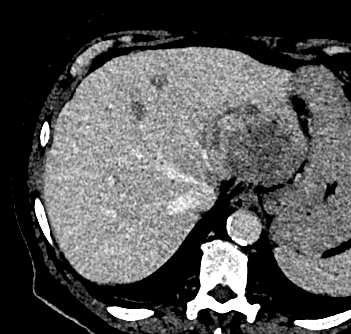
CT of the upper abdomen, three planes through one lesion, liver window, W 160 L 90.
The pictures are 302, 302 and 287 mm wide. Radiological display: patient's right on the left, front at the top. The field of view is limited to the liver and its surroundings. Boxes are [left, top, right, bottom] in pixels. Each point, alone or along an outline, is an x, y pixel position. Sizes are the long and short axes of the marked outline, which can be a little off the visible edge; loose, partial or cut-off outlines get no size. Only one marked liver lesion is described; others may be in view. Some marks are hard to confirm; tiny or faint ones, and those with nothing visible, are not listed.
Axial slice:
There is a large hypoattenuating mass lesion in the left lobe. It is hypoattenuating to the liver parenchyma by about 30 HU (70 versus 100 HU). Position: (251, 143).
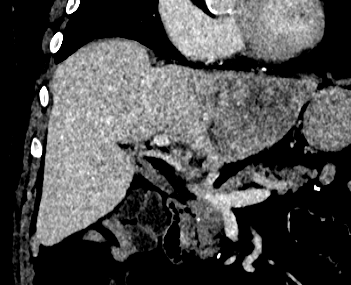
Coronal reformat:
9.8 x 7.1 cm. Its bounding box is [204, 72, 307, 157].
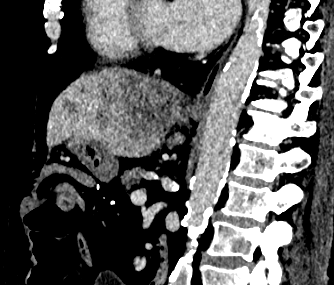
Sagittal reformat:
Position: (144, 105).
Summary: Large hypoattenuating mass lesion in the left lobe.